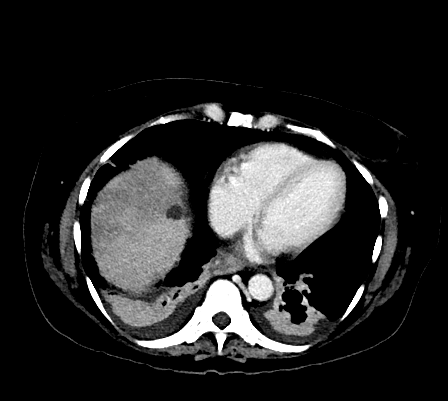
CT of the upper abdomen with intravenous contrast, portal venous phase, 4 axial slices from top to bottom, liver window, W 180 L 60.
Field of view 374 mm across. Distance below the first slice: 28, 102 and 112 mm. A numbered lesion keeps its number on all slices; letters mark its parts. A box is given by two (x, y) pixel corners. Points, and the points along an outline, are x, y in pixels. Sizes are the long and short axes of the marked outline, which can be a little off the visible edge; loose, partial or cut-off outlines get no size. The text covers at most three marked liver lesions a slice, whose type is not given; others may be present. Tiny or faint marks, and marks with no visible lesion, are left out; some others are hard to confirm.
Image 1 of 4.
(1) Hypoattenuating lesion in the liver, about 15 by 13 mm. Its attenuation is about 5 HU; the adjacent liver is about 70 HU. Its margin is well defined. Location on the image: (166, 205)-(183, 219).
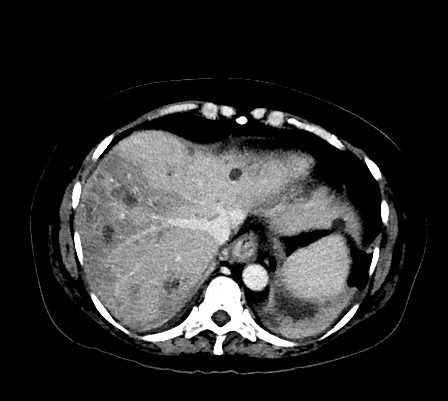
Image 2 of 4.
This slice shows at least eight marked areas, which belong to at least four liver lesions. (2a) Large slightly hypoattenuating part, mainly in the right lobe, at (115, 167). It is larger on the slices below. (3) Mildly hypoattenuating lesion, in the left liver lobe, at (260, 167). This slice passes near its upper end. (2b) Round hypoattenuating part, in the right liver lobe, at (107, 233). This slice passes near its upper end. Part 2a's attenuation is about 50 HU; the adjacent liver is about 65 HU. Its outline is notched, as when neighboring lesions touch.
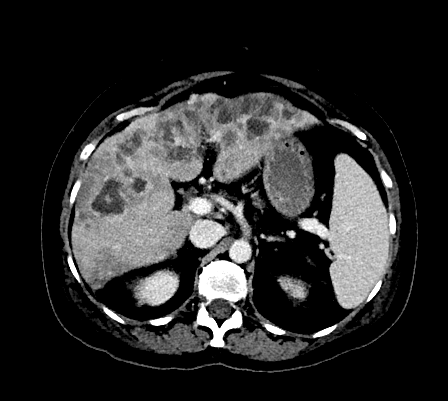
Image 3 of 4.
There are at least six marked areas on this slice; they are parts of at least five liver lesions. (3) Large hypoattenuating lesion mostly in the left hepatic lobe, subcapsular, at (176, 137). (4) Lobulated hypoattenuating lesion mostly in the right hepatic lobe, at (113, 196). (2a) Hypoattenuating part, in the right liver lobe, posteriorly, at (106, 257). This slice passes near its lower end. Lesion 3 measures about 45 HU against about 80 HU in the liver around it. It is partially enhancing, ranging from about 15 to 80 HU.
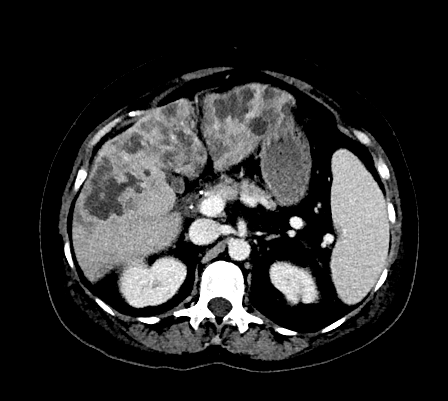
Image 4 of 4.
This slice shows seven marked areas, which belong to four liver lesions. (3a) Large hypoattenuating part, in the left liver lobe, subcapsular, at (268, 111). (3b) Lobulated hypoattenuating part, 59 by 50 mm overall, mainly in the left lobe, within (141, 101)-(204, 167). (4) Hypoattenuating lesion, in the right hepatic lobe, at (107, 194). Part 3a measures about 40 HU against about 90 HU in the liver around it. It is partially enhancing, ranging from about 15 to 80 HU.
Summary: The scan holds more than 15 marked liver lesions in both lobes.